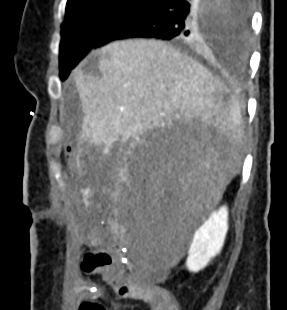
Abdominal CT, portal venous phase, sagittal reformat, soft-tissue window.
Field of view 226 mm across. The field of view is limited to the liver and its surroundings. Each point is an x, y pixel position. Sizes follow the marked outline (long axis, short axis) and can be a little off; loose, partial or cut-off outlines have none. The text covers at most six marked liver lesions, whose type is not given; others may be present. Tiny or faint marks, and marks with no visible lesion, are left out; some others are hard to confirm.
- Findings: Two focal liver lesions are marked on this plane. (1) Large lobulated poorly enhancing, hypoattenuating lesion in the right liver lobe, at (173, 179). (2) Lobulated hypoattenuating, poorly enhancing focal lesion, 2.6 x 1.9 cm overall, in the right hepatic lobe, anteriorly, subcapsular, at (91, 66).
- Appearance: Lesion 1 measures about 55 HU against about 110 HU in the liver around it. Its outline is notched, as when neighboring lesions touch.
- Impression: Two liver lesions in the right lobe on this plane.